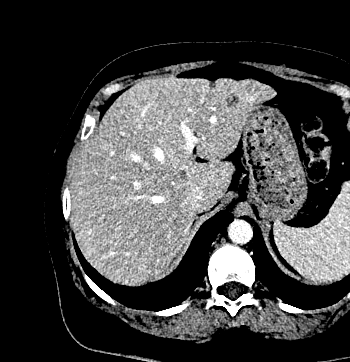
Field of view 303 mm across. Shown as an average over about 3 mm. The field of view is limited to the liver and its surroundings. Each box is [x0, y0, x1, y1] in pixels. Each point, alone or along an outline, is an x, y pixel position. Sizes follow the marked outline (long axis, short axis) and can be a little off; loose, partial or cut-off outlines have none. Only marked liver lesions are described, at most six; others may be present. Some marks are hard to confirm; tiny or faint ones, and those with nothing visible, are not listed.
CT abdomen, portal venous phase, axial image, liver window.
Two focal liver lesions are marked on this slice. (1) 11 by 10 mm round poorly enhancing, hypoattenuating lesion in the left hepatic lobe, outline 231,95 234,95 237,97 237,102 235,105 229,106 227,104 226,99 227,97. (2) Hypoattenuating lesion, in the liver, at (183, 173). Lesion 1 is hypoattenuating to the liver parenchyma by about 40 HU (45 versus 85 HU).